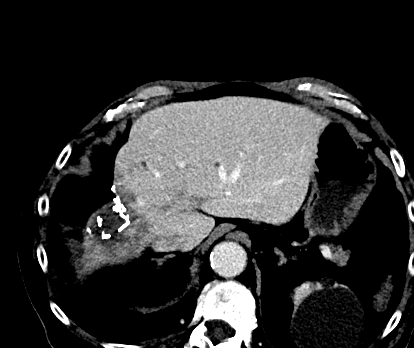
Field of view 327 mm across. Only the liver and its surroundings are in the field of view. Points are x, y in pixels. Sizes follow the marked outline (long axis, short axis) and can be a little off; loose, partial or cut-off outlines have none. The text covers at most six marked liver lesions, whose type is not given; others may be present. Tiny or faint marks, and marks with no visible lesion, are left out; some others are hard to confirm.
Abdominal CT, portal venous phase, axial slice, liver window.
- Findings: Heterogeneous mass in the liver, abutting the liver capsule.
- Appearance: A markedly hyperattenuating focus of over 1000 HU lies within it.
- Position: It lies at (114, 227).
- Impression: Heterogeneous mass in the liver on this slice.